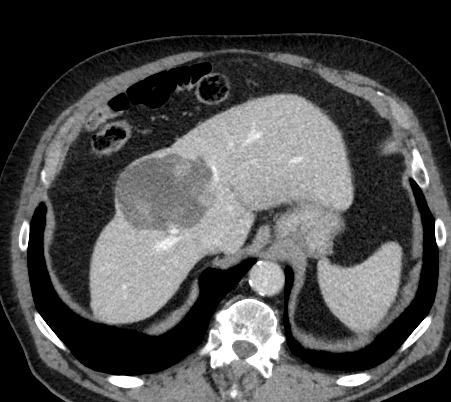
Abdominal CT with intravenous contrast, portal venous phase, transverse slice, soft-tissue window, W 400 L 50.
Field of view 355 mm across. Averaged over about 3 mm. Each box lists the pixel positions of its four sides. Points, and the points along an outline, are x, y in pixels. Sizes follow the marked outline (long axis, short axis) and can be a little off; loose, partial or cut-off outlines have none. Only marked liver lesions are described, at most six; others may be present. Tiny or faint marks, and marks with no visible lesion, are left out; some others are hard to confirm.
An ovoid hypoattenuating mass is seen in the liver, subcapsular; it measures about 7.9 x 6.0 cm on this slice. It is hypoattenuating to the liver parenchyma by about 85 HU (45 versus 130 HU). It is partially enhancing, ranging from about 20 to 90 HU. It is well defined. Its outline runs through (168, 154) (176, 154) (192, 161) (198, 157) (203, 159) (212, 174) (209, 183) (213, 195) (212, 202) (199, 221) (190, 227) (172, 224) (165, 230) (137, 229) (125, 219) (118, 207) (116, 196) (118, 180) (128, 168) (136, 163).